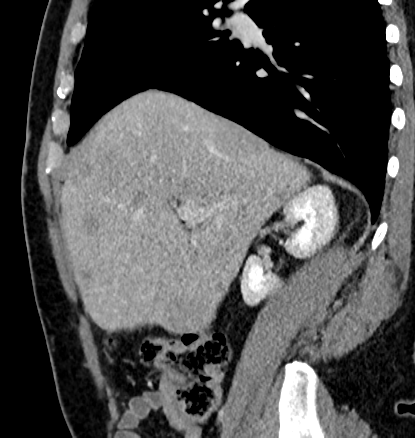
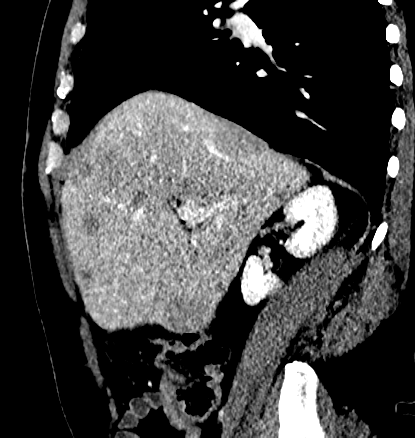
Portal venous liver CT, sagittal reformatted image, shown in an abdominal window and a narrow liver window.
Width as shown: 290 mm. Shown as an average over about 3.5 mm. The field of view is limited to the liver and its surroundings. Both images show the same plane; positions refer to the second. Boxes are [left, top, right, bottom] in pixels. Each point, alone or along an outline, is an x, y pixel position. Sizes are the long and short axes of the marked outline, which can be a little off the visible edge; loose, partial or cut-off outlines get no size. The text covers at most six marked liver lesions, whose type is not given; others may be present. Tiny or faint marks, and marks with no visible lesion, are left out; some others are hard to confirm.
This plane shows at least five marked liver lesions. (1) Faintly hypoattenuating lesion in the liver, at (184, 309). (2) 18 x 16 mm round hypoattenuating focal lesion in the left hepatic lobe, outline 86,212 100,213 101,215 100,225 95,234 85,234 81,231 81,217. (3) Rounded hypoattenuating focal lesion, 11 x 10 mm, in the left hepatic lobe, outline 83,162 89,162 93,166 92,171 88,175 84,175 79,171 80,164. (4) 10 x 8 mm hypoattenuating lesion in the liver, outline 138,190 141,190 144,193 144,198 141,202 137,202 136,204 133,201 133,195. (5) Hypoattenuating lesion, 6 mm, in the left liver lobe, outline 84,272 88,273 88,278 84,278 82,275. At this size, lesion 5 is too small to characterize. Lesion 1 measures about 80 HU against about 95 HU in the liver around it.